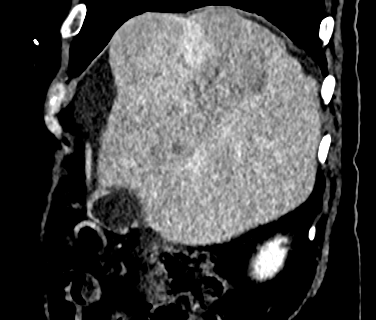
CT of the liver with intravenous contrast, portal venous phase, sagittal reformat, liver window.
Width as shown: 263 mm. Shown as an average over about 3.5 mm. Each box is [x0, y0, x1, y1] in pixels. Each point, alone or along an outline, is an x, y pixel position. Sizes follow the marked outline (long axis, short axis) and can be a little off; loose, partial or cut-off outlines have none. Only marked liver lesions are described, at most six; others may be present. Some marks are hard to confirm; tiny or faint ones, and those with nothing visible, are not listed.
This plane shows at least two marked areas that join into one lesion outside it. (1a) Large mildly hypoattenuating part, in the right hepatic lobe, at (237, 66). (1b) Hypoattenuating part, 0.7 cm, in the right hepatic lobe, outline 173,144 178,144 180,146 180,151 174,151. Part 1a measures about 90 HU against about 105 HU in the liver around it. Its outline is notched, as when neighboring lesions touch.